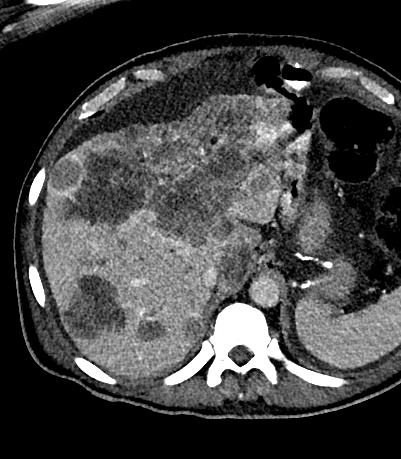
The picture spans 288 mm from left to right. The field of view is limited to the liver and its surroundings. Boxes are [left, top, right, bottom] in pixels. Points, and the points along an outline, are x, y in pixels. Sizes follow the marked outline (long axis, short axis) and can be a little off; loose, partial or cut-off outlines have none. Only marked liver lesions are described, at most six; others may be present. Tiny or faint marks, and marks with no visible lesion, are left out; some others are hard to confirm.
Portal venous CT of the liver, axial slice, liver window.
FINDINGS: There are six marked areas on this slice; they are parts of four liver lesions. (1a) Large hypoattenuating part, in the liver, at (109, 186). (2) 4.8 x 4.5 cm round poorly enhancing, hypoattenuating lesion in the right lobe, posteriorly, outline 84,275 97,275 109,282 115,288 117,300 126,313 126,323 122,329 118,331 106,332 94,339 75,337 69,331 63,319 63,312 68,306 77,288 79,278. (1b) Poorly enhancing, hypoattenuating part, 3.1 x 2.4 cm, in the liver, outline 239,246 245,246 251,251 252,261 249,271 241,282 235,284 226,283 222,281 218,276 218,260 224,249 227,247. (3) Oval poorly enhancing, hypoattenuating lesion, 2.0 x 1.5 cm, in the right liver lobe, toward the back, outline 146,320 159,322 164,329 163,334 156,339 141,339 137,334 137,330 139,324. (4) 1.5 x 1.4 cm round hypoattenuating lesion in the liver, outline 189,320 199,321 203,325 204,330 202,335 197,338 193,338 187,335 184,327. (1c) Hypoattenuating part in the left hepatic lobe, at (261, 185). Part 1a's attenuation is about 60 HU; the adjacent liver is about 100 HU. It enhances only in part, measuring from about 30 to 90 HU. It may consist of adjoining lesions.
Impression: Multiple liver lesions in both lobes. All are hypoattenuating to the liver.